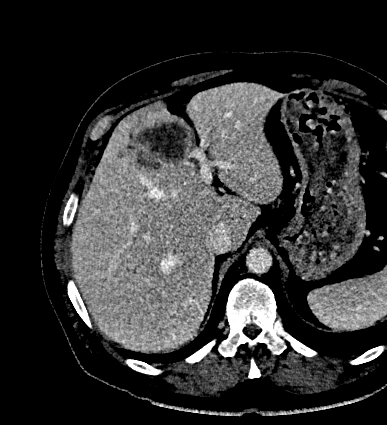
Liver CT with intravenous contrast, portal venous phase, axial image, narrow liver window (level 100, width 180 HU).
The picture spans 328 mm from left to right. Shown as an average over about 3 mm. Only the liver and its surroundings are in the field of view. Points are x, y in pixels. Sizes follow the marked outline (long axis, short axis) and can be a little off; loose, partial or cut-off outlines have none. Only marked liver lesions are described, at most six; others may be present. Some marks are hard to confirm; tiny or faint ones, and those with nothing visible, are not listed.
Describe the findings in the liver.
This slice shows an ovoid hypoattenuating mass in the liver, about 53 x 39 mm.
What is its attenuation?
Its attenuation is about 45 HU; the adjacent liver is about 105 HU. It enhances only in part, measuring from about 20 to 90 HU.